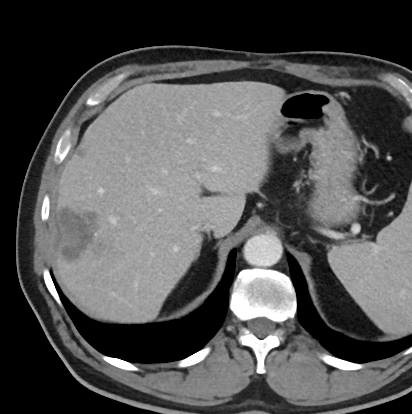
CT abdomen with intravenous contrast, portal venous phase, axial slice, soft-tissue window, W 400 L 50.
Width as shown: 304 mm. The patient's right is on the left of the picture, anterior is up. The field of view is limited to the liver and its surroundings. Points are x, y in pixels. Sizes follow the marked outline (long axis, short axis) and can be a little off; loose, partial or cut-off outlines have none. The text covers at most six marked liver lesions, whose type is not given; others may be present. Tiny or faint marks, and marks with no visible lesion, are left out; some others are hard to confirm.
{"findings": "Two focal liver lesions are marked on this slice. (1) Round poorly enhancing, hypoattenuating lesion, 41 x 37 mm, in the right hepatic lobe, at (74, 232). (2) Hypoattenuating focal lesion, 5 mm, in the right lobe, anteriorly, at (81, 153). Lesion 2 is too small to characterize.", "appearance": "Lesion 1's attenuation is about 40 HU; the adjacent liver is about 95 HU.", "impression": "Multiple liver lesions in the right lobe, up to 4.1 cm here."}